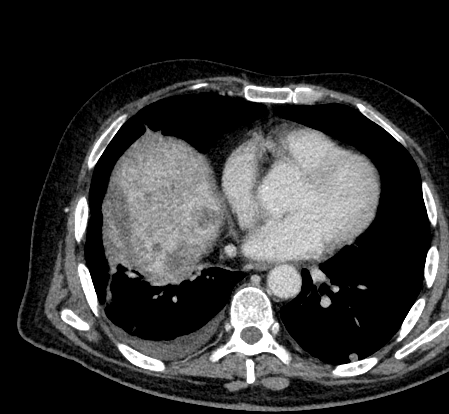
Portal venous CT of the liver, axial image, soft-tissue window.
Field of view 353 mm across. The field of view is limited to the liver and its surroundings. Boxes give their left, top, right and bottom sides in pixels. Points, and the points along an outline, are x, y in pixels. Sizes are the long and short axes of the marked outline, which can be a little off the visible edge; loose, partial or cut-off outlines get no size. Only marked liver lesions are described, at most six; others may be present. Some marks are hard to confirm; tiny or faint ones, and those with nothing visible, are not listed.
FINDINGS: Large mass lesion with heterogeneous contrast enhancement mostly in the right hepatic lobe. It is larger on the slices below. It ranges from about 50 to 125 HU. It lies at (164, 221).
IMPRESSION: Large mass lesion with heterogeneous contrast enhancement mostly in the right hepatic lobe.